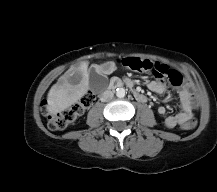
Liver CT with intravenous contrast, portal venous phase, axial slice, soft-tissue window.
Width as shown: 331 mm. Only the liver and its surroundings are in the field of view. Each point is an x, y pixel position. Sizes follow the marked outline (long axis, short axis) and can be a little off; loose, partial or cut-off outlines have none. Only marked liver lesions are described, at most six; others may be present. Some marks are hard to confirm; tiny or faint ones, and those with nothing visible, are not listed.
This slice shows at least two marked areas that join into one lesion outside it. (1a) Hypoattenuating, poorly enhancing part mostly in the right hepatic lobe, at (74, 77). It is larger on the slices above. (1b) Hypoattenuating part in the liver, at (106, 67). It is larger on the slices above. Part 1a is hypoattenuating to the liver parenchyma by about 45 HU (50 versus 95 HU).